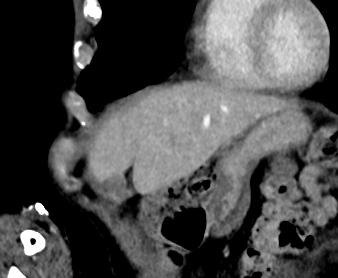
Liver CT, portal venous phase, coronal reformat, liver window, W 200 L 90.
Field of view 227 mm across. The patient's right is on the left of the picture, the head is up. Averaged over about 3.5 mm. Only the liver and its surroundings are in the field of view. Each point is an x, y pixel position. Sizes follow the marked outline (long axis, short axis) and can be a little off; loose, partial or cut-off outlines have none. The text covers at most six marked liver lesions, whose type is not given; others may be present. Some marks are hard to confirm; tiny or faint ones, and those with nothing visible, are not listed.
Findings: Hypoattenuating focal lesion in the right hepatic lobe. It is hypoattenuating to the liver parenchyma by about 40 HU (70 versus 110 HU). Position: (114, 184).
Conclusion: Hypoattenuating focal lesion in the right hepatic lobe on this plane.